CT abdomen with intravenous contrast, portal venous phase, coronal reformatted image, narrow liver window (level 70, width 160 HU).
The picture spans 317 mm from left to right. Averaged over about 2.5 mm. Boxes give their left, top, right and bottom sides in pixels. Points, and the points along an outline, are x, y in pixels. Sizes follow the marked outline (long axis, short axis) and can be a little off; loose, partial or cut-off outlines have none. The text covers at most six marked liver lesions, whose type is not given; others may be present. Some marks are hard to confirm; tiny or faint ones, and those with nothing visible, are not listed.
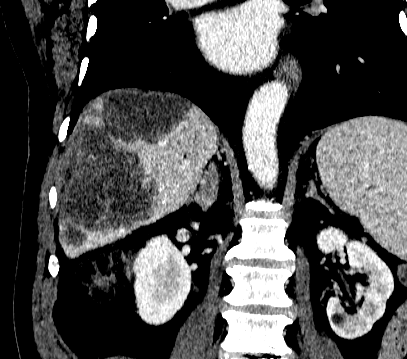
Description: Lobulated hypoattenuating mass lesion in the right lobe, subcapsular, about 14.8 x 8.6 cm overall. It measures about 30 HU against about 95 HU in the liver around it. Its outline is notched, as when neighboring lesions touch. Location on the image: left=59, top=89, right=190, bottom=247.
Impression: Lobulated hypoattenuating mass lesion, 14.8 cm, in the right lobe.